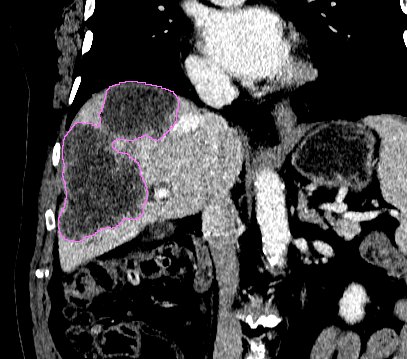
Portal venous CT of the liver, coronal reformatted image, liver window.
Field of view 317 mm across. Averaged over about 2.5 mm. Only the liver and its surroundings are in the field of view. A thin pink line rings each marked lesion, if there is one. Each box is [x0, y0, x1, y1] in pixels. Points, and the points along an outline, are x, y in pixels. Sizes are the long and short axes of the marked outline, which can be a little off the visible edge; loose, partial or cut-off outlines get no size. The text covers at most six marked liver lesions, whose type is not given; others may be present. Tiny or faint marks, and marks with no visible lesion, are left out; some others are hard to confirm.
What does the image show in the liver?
This plane shows a lobulated hypoattenuating mass in the right hepatic lobe, abutting the liver capsule, about 14.1 x 7.9 cm overall.
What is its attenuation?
Its attenuation is about 30 HU; the adjacent liver is about 95 HU. It may consist of adjoining lesions.